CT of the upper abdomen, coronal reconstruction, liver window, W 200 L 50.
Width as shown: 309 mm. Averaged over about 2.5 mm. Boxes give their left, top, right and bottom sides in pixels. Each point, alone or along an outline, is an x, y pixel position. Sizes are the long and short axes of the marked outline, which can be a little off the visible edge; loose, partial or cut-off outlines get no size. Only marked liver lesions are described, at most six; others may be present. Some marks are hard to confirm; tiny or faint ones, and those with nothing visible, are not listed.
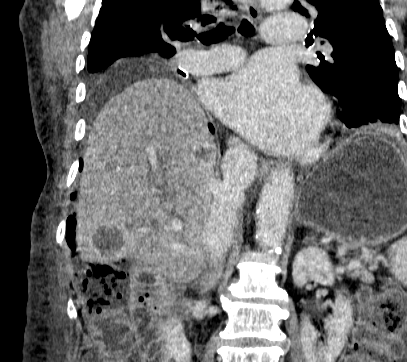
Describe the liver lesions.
At least two marked liver lesions are seen on this plane. (1) Round hypoattenuating focal lesion, 2.3 x 2.2 cm, in the right lobe, within left=93, top=226, right=122, bottom=253. (2) Hypoattenuating lesion, 1.3 x 1.2 cm, in the liver, within left=196, top=147, right=212, bottom=161.
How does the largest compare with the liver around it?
Lesion 1's attenuation is about 30 HU; the adjacent liver is about 70 HU.